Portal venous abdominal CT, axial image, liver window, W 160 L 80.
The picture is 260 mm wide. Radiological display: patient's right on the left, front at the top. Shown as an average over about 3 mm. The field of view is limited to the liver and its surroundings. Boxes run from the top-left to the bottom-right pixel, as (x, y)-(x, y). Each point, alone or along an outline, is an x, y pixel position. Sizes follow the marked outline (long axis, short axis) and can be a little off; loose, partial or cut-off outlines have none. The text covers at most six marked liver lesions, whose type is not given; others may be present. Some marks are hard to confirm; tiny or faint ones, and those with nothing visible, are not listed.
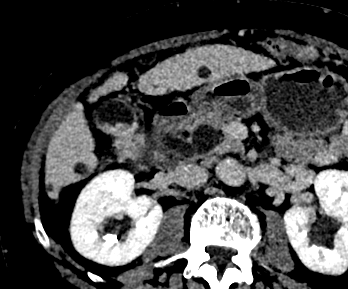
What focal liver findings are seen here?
Three focal liver lesions are marked on this slice. (1) 1.1 x 1.0 cm hypoattenuating lesion in the left hepatic lobe, outline (202, 66) (205, 66) (210, 71) (210, 75) (207, 78) (201, 78) (197, 74) (198, 69). (2) Hypoattenuating lesion, 1.1 x 0.9 cm, in the right liver lobe, outline (77, 163) (82, 163) (86, 166) (87, 171) (85, 174) (81, 175) (74, 171) (74, 166). (3) Hypoattenuating focal lesion, 0.7 cm, in the right lobe, subcapsular, within (46, 184)-(54, 192). At this size, lesion 3 is too small to characterize.
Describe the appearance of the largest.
Lesion 1 is hypoattenuating to the liver parenchyma by about 70 HU (20 versus 90 HU). It is well defined.